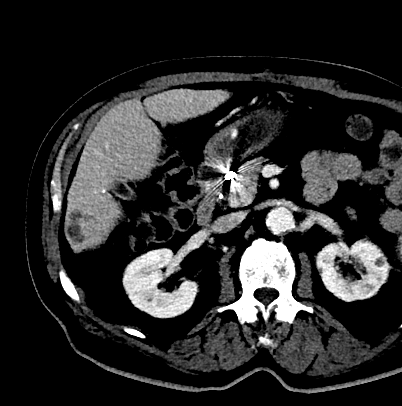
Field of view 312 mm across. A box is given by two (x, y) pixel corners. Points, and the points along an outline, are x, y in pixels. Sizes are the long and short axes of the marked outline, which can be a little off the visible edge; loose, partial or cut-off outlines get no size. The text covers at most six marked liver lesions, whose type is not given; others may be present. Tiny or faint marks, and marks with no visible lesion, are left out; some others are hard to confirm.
Portal venous CT of the liver, transverse slice, liver window, W 160 L 80.
Lobulated hypoattenuating, poorly enhancing lesion in the right liver lobe, abutting the liver capsule. It is larger on the slices above. Its attenuation is about 45 HU; the adjacent liver is about 90 HU. Its outline is notched, as when neighboring lesions touch. It lies at (74, 231).